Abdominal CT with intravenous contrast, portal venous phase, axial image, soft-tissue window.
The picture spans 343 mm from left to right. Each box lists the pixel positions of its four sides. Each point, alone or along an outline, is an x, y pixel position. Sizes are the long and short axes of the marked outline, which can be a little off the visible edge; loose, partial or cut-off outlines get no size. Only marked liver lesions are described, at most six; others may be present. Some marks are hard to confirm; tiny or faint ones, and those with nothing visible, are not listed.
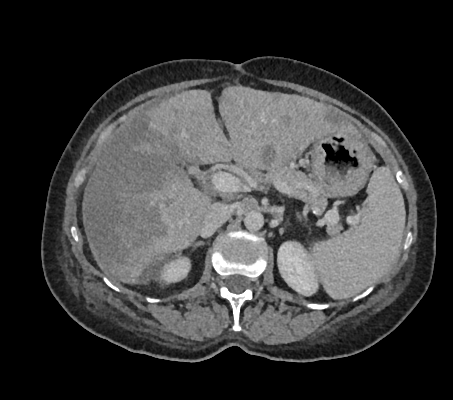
On this image: At least four marked liver lesions are seen on this slice. (1) Lobulated hypoattenuating, poorly enhancing mass mostly in the right hepatic lobe, subcapsular, 124 by 64 mm overall, within left=84, top=114, right=182, bottom=276. (2) Hypoattenuating, poorly enhancing lesion, 16 by 13 mm, in the left liver lobe, within left=325, top=109, right=345, bottom=125. (3) Poorly enhancing, hypoattenuating lesion, 15 by 12 mm, in the left lobe, within left=261, top=145, right=276, bottom=164. (4) Hypoattenuating focal lesion in the left liver lobe, at (287, 120). This slice passes near its upper end. Lesion 1 is hypoattenuating to the liver parenchyma by about 35 HU (35 versus 70 HU). It may consist of adjoining lesions.
Impression: Multiple liver lesions in both lobes, up to 12.4 cm here. All are hypoattenuating to the liver.